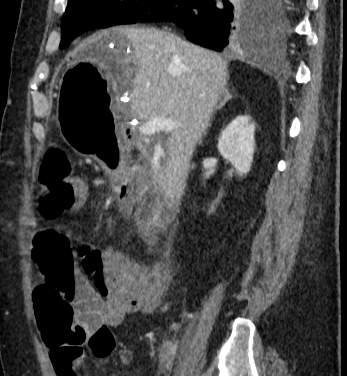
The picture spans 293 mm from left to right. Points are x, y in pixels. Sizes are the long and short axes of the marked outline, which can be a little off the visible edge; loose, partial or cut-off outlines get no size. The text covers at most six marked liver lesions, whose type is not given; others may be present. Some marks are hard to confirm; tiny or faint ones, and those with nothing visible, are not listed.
Portal venous CT of the liver, sagittal reformat, abdominal window (level 50, width 400 HU).
Description: No marked lesion here. Liver attenuation is about 95 HU.